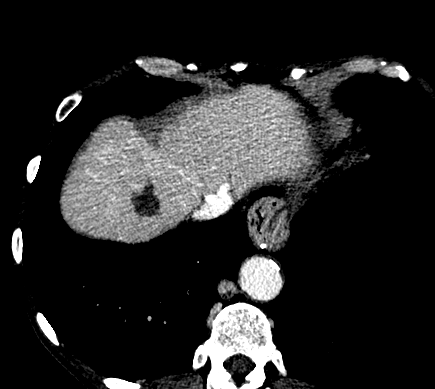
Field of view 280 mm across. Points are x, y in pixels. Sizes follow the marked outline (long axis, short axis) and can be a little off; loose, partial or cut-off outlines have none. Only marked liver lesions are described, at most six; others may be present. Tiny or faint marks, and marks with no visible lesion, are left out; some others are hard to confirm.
CT abdomen, portal venous phase, transverse slice, liver window, W 150 L 100.
There is a hypoattenuating focal lesion in the liver, measuring about 20 x 19 mm. It is hypoattenuating to the liver parenchyma by about 75 HU (40 versus 115 HU). It is well circumscribed.